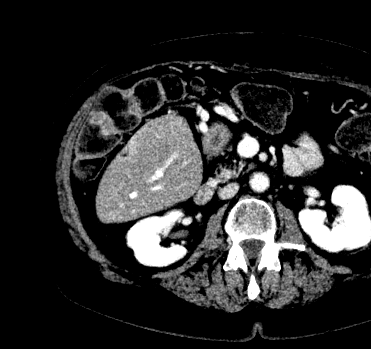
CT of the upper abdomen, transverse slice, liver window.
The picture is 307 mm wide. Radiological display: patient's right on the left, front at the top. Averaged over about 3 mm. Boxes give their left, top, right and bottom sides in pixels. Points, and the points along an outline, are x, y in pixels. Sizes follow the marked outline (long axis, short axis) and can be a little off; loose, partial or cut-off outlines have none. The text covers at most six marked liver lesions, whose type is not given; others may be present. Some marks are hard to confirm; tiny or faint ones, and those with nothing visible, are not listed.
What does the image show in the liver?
Hypoattenuating lesion in the right hepatic lobe.
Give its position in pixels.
Position: (125, 153).